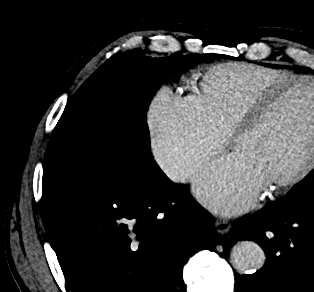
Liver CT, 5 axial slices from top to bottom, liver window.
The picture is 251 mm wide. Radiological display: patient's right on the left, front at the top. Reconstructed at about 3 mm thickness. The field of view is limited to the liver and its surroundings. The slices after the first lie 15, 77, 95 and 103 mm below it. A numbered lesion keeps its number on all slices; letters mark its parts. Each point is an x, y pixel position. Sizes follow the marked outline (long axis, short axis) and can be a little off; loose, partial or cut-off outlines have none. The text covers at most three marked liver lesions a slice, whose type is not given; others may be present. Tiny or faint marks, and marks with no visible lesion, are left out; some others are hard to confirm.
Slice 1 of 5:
No liver lesion is outlined on this slice.
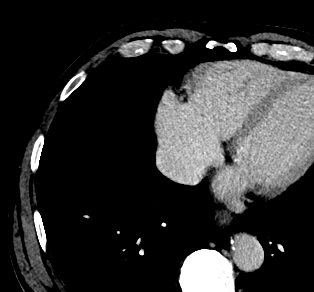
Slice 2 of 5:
No liver lesion is outlined on this slice.
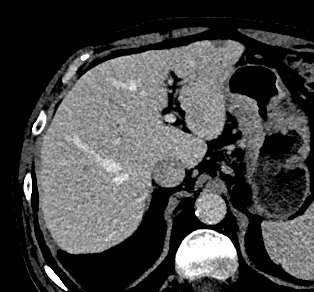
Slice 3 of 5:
(1) A hypoattenuating lesion is seen in the left liver lobe; it measures about 14 by 6 mm on this slice. Location on the image: (223, 43).
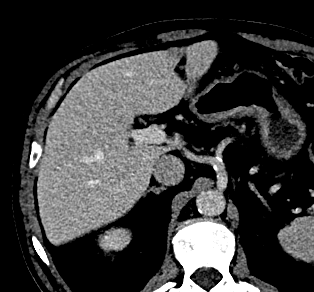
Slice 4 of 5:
(2) A hypoattenuating focal lesion is seen in the left lobe, subcapsular; it measures about 12 by 10 mm on this slice. It measures about 65 HU against about 90 HU in the liver around it. Location on the image: (175, 54).
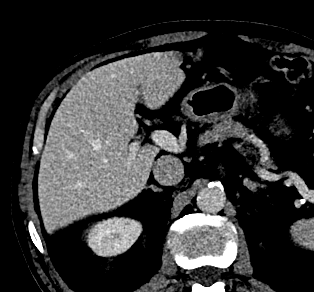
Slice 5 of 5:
(2) Hypoattenuating lesion in the left lobe, about 9 by 6 mm. It lies at (178, 55).
Impression: Two liver lesions are marked in the scan in the left lobe. The largest by volume spans 13 mm transverse, 11 mm anteroposterior and 13 mm craniocaudal, volume about 0.79 mL.